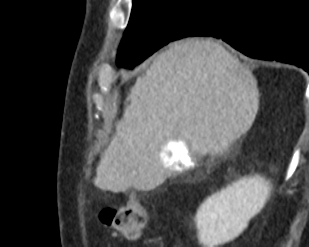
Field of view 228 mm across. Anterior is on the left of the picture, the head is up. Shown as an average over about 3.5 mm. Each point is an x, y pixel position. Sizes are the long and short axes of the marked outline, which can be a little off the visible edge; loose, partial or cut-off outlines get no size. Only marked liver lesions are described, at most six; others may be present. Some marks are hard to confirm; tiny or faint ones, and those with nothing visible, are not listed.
CT abdomen, sagittal reformatted image, soft-tissue window.
This plane shows a round hyperattenuating lesion in the right lobe, about 27 x 24 mm. Its attenuation is about 235 HU; the adjacent liver is about 95 HU. Its attenuation is heterogeneous. It contains markedly hyperattenuating material (over 300 HU).